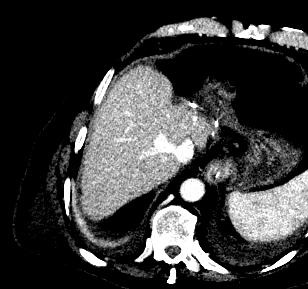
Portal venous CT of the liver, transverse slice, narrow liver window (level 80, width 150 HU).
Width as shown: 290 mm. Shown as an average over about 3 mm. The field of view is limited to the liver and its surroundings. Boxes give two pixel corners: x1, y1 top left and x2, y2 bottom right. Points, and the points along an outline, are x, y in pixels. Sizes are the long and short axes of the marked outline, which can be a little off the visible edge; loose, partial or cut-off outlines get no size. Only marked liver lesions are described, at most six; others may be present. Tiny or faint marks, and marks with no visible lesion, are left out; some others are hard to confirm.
- Findings: No liver lesion is outlined on this slice. The liver measures about 105 HU.